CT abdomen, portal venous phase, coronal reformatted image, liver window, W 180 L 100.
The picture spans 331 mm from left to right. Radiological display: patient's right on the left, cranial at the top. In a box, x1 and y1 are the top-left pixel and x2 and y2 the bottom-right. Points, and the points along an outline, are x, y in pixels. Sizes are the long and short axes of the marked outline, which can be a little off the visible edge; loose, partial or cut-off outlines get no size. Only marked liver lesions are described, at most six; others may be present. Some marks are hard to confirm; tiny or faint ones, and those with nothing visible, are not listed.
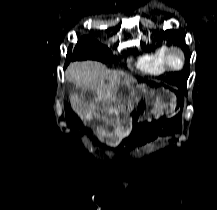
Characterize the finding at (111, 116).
Large hypoattenuating mass lesion mostly in the left hepatic lobe. It measures about 75 HU against about 100 HU in the liver around it. It could be a cluster of lesions or two adjacent lesions that have merged.
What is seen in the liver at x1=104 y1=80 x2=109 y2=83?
Hypoattenuating lesion in the left hepatic lobe, about 9 x 7 mm. At this size it is too small to characterize.